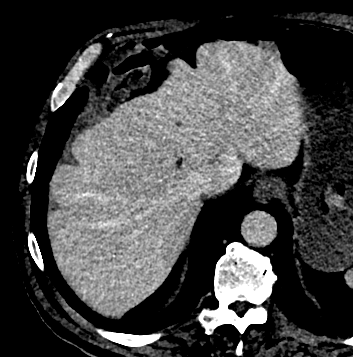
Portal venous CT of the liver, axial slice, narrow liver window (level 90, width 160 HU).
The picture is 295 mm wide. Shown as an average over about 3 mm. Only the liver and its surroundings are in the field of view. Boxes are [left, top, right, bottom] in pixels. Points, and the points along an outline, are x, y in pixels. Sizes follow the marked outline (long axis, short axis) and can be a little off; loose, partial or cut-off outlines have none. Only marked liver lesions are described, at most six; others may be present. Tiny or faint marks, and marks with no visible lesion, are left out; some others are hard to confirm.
- Findings: There is a hypoattenuating focal lesion in the liver, measuring about 9 by 6 mm. At this size it is too small to characterize.
- Position: Its bounding box is [176, 158, 182, 167].
- Impression: Hypoattenuating focal lesion in the liver, 9 mm on this slice.